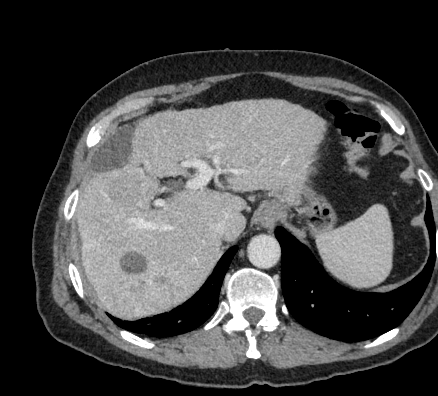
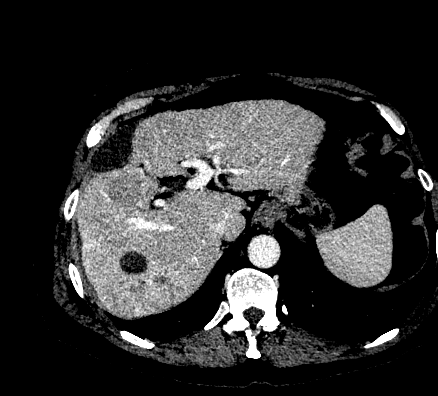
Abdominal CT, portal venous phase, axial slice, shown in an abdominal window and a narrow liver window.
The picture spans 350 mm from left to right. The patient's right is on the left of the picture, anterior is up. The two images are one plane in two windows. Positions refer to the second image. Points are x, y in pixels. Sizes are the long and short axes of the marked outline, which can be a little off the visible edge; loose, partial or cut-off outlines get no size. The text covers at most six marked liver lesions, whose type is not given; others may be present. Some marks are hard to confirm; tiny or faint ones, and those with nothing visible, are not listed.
FINDINGS: Two focal liver lesions are marked on this slice. (1) Rounded faintly hypoattenuating lesion, 2.9 x 2.7 cm, in the right lobe, at (126, 190). (2) Rounded hypoattenuating lesion, 2.2 x 1.8 cm, in the right liver lobe, toward the back, at (131, 263). Lesion 1 measures about 90 HU against about 105 HU in the liver around it.
Conclusion: Two liver lesions in the right lobe, the largest 2.9 cm on this slice.